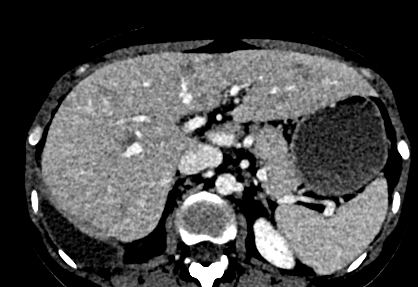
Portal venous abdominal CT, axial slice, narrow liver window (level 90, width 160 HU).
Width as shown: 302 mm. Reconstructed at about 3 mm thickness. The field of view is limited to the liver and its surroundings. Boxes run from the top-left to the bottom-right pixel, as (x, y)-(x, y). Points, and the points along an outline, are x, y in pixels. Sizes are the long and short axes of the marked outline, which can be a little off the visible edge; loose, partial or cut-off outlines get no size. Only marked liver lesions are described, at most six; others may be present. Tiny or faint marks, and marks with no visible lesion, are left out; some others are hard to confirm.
Findings: A round hypoattenuating lesion is seen in the left lobe; it measures about 10 x 10 mm on this slice. It is hypoattenuating to the liver parenchyma by about 25 HU (75 versus 100 HU). Its edge follows (188, 61) (191, 62) (193, 70) (189, 73) (185, 73) (182, 71) (181, 66).
IMPRESSION: Round hypoattenuating lesion in the left lobe, up to 1.0 cm here.